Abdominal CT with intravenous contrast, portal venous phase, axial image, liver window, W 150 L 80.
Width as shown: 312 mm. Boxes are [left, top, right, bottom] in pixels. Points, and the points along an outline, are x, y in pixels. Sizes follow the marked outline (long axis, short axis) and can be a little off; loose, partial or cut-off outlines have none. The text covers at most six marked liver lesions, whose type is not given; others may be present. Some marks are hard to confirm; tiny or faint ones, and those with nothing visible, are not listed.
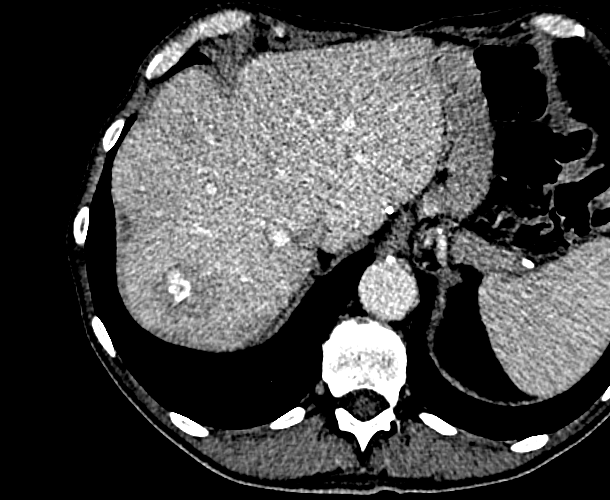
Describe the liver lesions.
There is a hyperattenuating lesion in the right lobe.
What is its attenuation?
Its attenuation is about 130 HU; the adjacent liver is about 95 HU.
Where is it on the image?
Location on the image: (182, 286).